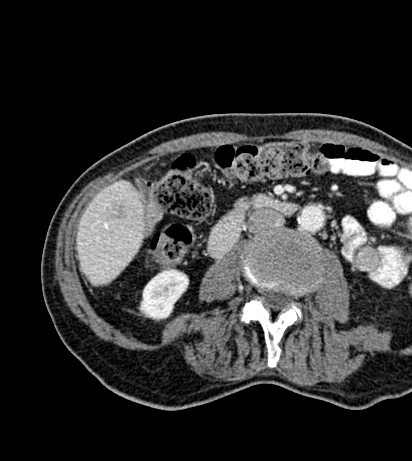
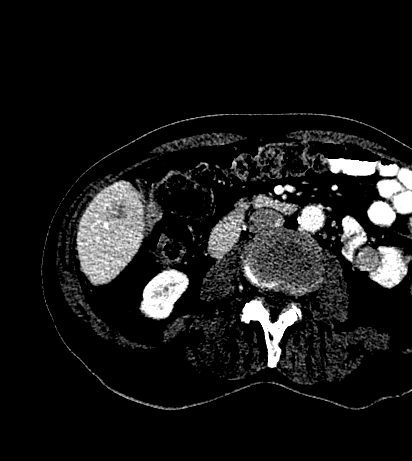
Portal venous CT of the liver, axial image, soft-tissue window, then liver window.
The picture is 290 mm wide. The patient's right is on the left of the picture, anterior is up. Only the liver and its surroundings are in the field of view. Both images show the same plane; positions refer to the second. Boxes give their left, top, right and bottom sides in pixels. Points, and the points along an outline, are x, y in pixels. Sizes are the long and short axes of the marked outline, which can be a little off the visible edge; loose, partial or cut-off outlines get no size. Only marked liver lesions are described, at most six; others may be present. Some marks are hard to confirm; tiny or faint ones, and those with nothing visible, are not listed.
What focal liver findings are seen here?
Hypoattenuating lesion in the right lobe. It is larger on the slices below.
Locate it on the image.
It lies at (119, 209).